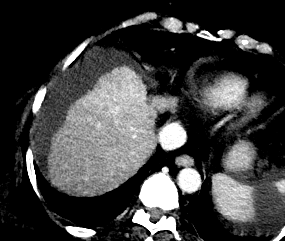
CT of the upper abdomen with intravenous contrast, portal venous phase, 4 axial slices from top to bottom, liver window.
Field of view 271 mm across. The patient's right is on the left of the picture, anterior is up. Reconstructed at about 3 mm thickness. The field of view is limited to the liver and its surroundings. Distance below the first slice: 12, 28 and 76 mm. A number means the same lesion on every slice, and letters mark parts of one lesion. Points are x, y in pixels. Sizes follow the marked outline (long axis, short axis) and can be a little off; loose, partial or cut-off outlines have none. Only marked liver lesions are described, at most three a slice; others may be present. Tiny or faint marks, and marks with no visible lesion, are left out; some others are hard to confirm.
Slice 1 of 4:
(1) Hyperattenuating lesion in the liver. It is hyperattenuating to the liver parenchyma by about 20 HU (100 versus 80 HU). It lies at (119, 89).
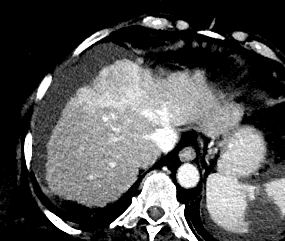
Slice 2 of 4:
(1) A large faintly hyperattenuating mass is seen in the liver. It is hyperattenuating to the liver parenchyma by about 15 HU (100 versus 85 HU). Location on the image: (117, 85).
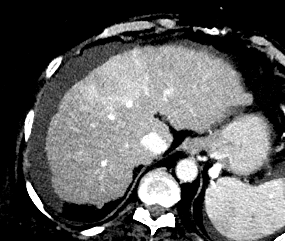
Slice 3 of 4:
(1) Large slightly hyperattenuating lesion in the liver. It is hyperattenuating to the liver parenchyma by about 15 HU (100 versus 85 HU). It lies at (119, 82).
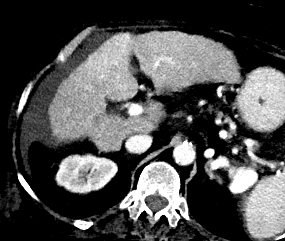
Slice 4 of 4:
(1) There is a slightly hyperattenuating lesion in the liver. It is larger on the slices above. It measures about 105 HU against about 90 HU in the liver around it. Location on the image: (114, 47).
Conclusion: The scan holds one marked liver lesion.